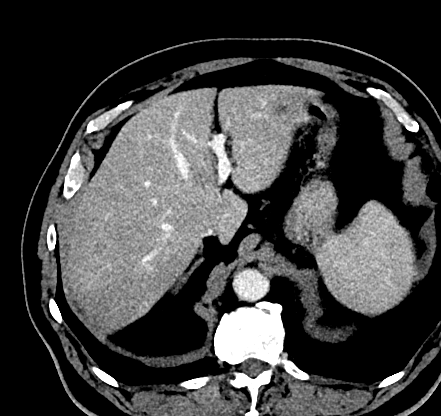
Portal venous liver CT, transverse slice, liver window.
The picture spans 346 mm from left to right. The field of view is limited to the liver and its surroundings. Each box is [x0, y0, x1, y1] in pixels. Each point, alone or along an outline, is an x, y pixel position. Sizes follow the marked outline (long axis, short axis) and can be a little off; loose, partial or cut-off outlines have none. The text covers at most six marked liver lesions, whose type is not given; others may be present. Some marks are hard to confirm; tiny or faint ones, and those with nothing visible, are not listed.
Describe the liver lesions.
Two marked liver lesions are seen on this slice. (1) Faintly hypoattenuating lesion in the left lobe, at (201, 176). (2) Poorly enhancing, hypoattenuating focal lesion, in the left lobe, at (280, 110).
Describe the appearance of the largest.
Lesion 1 measures about 70 HU against about 85 HU in the liver around it.